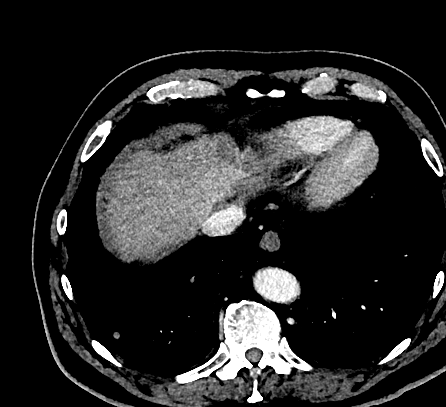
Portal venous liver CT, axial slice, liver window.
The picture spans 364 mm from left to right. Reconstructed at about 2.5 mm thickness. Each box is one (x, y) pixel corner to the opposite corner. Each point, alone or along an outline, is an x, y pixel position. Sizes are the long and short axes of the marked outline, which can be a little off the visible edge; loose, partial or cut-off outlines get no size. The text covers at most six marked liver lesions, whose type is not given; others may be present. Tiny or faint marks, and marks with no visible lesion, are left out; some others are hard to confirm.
There is a lobulated hypoattenuating lesion in the left lobe. This slice passes near its upper end. It measures about 55 HU against about 75 HU in the liver around it. Its outline is notched, as when neighboring lesions touch. Location on the image: (224, 149).